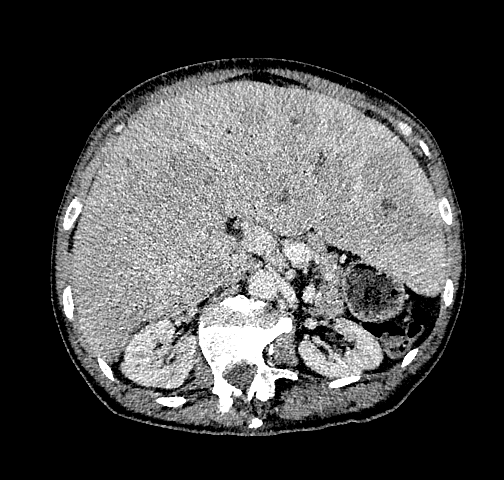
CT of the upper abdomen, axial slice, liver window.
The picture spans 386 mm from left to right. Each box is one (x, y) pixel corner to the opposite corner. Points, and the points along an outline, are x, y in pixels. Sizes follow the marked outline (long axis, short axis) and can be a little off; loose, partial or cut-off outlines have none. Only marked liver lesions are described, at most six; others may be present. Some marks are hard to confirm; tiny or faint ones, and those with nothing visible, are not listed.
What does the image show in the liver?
This slice shows at least seven marked areas, which belong to at least six liver lesions. (1a) Lobulated slightly hypoattenuating part, in the left hepatic lobe, at (378, 170). (2) Faintly hypoattenuating lesion, in the left hepatic lobe, at (335, 177). (3) Slightly hypoattenuating lesion in the left hepatic lobe, at (303, 122). (4) Mildly hypoattenuating focal lesion, in the left liver lobe, at (252, 115). (1b) Hypoattenuating part, in the left hepatic lobe, at (384, 206). (5) Hypoattenuating lesion in the left hepatic lobe, at (280, 192). This slice passes near its lower end.
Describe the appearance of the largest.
Part 1a's attenuation is about 65 HU; the adjacent liver is about 75 HU. It could be a cluster of lesions or two adjacent lesions that have merged.